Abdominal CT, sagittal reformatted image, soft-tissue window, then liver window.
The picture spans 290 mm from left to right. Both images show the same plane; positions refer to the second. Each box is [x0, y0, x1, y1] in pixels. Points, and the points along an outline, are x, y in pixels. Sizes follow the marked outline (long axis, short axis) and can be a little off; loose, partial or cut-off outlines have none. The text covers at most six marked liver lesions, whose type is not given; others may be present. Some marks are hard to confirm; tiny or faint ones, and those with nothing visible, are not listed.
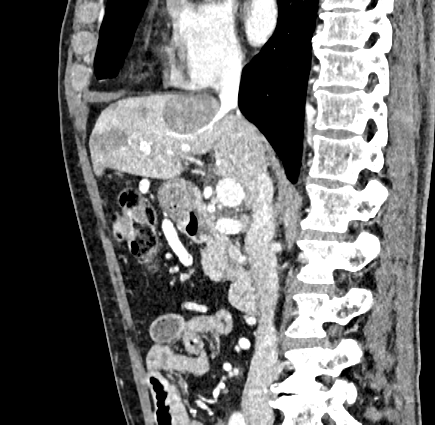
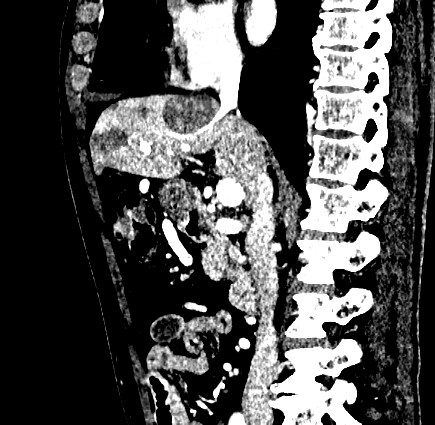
{"findings": "This plane shows at least two marked liver lesions. (1) Ovoid hypoattenuating lesion, 36 x 27 mm, in the left liver lobe, outline 176,93 208,96 213,102 215,108 214,115 210,121 192,133 176,133 175,131 170,130 167,127 162,115 162,108 166,99. (2) Oval hypoattenuating lesion, 24 x 16 mm, in the left liver lobe, outline 110,128 124,129 127,134 127,142 125,145 118,151 103,151 102,149 96,148 93,145 93,137 96,132 106,131.", "appearance": "Lesion 1's attenuation is about 95 HU; the adjacent liver is about 155 HU. It is well circumscribed.", "impression": "Multiple liver lesions in the left lobe, up to 3.6 cm here."}